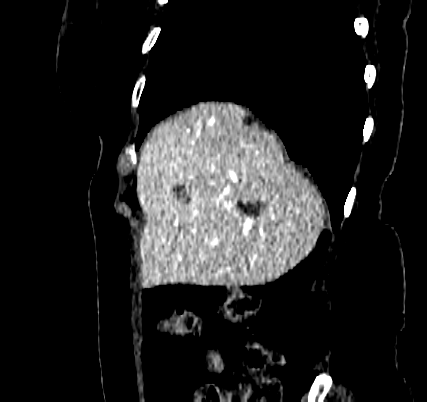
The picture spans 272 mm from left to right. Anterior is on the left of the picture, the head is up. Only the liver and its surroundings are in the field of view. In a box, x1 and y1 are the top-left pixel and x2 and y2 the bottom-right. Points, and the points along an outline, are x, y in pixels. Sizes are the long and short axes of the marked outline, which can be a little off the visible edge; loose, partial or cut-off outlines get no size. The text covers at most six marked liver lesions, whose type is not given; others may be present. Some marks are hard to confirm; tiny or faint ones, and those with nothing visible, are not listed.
CT of the liver, sagittal reformat, liver window.
On this image: This plane shows three marked liver lesions. (1) Hypoattenuating focal lesion, 1.8 x 1.0 cm, in the right liver lobe, outline 239,201 242,201 243,204 254,204 255,201 261,201 261,203 264,204 262,213 260,213 259,216 256,216 255,219 251,219 250,216 242,216 237,209. (2) Hypoattenuating lesion, 1.3 x 0.6 cm, in the right lobe, outline 176,185 182,185 184,194 187,198 186,203 184,203 183,200 178,200 174,191. (3) 0.9 x 0.7 cm hypoattenuating lesion in the right lobe, abutting the liver capsule, outline 248,113 252,113 252,115 255,116 253,125 245,125 244,119. Lesion 1's attenuation is about 65 HU; the adjacent liver is about 135 HU. It is well defined.
Impression: Three liver lesions in the right lobe, the largest 1.8 cm on this plane. All are hypoattenuating to the liver.